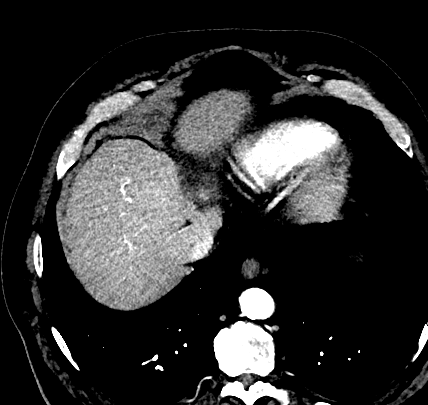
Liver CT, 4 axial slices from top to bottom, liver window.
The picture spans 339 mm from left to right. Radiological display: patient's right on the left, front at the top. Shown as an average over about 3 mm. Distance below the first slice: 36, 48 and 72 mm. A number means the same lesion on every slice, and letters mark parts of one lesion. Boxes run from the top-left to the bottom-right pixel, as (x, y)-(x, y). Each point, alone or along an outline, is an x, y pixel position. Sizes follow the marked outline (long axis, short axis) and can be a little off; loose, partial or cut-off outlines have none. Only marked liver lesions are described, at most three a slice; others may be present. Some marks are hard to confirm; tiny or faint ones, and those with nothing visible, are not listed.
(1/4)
No focal liver lesion is marked on this slice. Liver attenuation is about 80 HU.
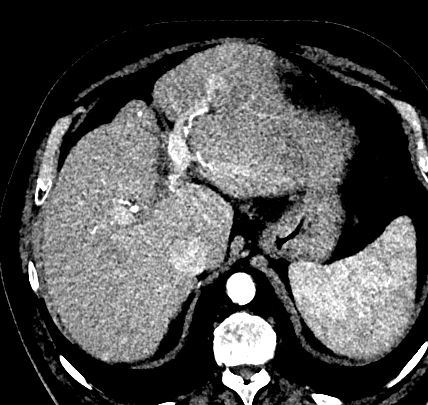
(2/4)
(1) There is a hyperattenuating focal lesion in the left lobe. It measures about 95 HU against about 70 HU in the liver around it. It lies at (216, 85).
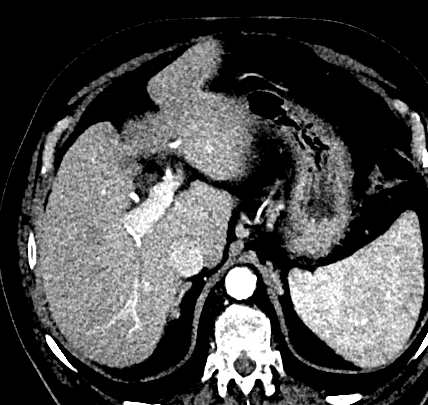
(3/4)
(2) There is a hyperattenuating focal lesion in the left hepatic lobe, measuring about 8 mm. It is too small to characterize. Its bounding box is (206, 145)-(214, 152).
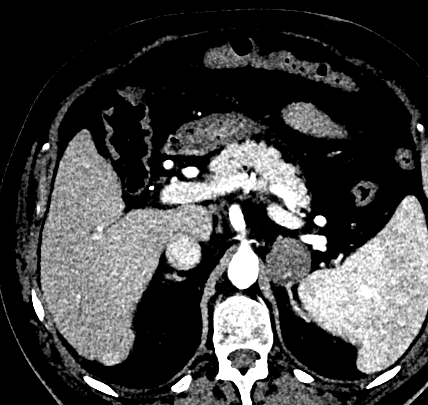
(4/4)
(3) This slice shows an oval hyperattenuating lesion in the right hepatic lobe, posteriorly, subcapsular, about 13 by 8 mm. It measures about 95 HU against about 70 HU in the liver around it. Position: (103, 355)-(118, 364).
IMPRESSION: Three marked liver lesions are seen on these slices in both lobes.